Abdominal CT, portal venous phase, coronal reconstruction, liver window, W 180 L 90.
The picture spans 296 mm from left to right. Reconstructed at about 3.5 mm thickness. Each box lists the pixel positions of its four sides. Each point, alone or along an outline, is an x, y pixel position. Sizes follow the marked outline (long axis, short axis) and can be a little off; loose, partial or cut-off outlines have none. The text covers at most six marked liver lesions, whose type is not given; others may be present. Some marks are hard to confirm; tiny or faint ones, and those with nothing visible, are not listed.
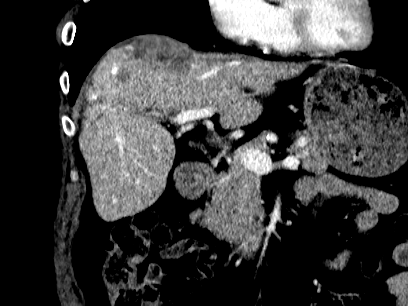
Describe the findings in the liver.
This plane shows three marked liver lesions. (1) Hypoattenuating lesion, 46 by 21 mm, mainly in the right lobe, subcapsular, outline (145, 36) (156, 37) (157, 39) (171, 40) (186, 48) (191, 52) (192, 56) (189, 63) (189, 68) (185, 72) (176, 73) (169, 71) (160, 62) (133, 57) (131, 54) (132, 41) (137, 39) (138, 37). (2) Hyperattenuating lesion, in the right hepatic lobe, at (92, 96). Only its margin lies in this plane. (3) Hypoattenuating lesion, 10 by 8 mm, in the right hepatic lobe, outline (121, 67) (123, 67) (128, 74) (127, 78) (123, 80) (118, 78) (118, 72).
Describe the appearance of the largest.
Lesion 1's attenuation is about 70 HU; the adjacent liver is about 105 HU.